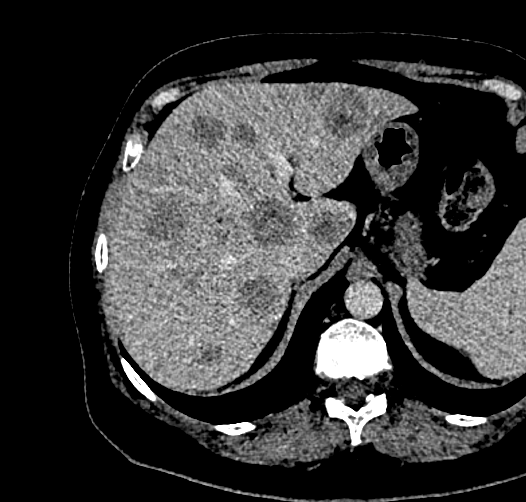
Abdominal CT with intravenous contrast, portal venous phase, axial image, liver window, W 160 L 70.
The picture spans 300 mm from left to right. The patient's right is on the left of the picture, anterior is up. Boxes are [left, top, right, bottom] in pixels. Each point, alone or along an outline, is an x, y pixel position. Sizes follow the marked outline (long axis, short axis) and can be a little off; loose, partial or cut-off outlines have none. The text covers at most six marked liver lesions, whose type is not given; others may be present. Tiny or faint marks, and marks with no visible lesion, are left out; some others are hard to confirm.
There are eight marked areas on this slice; they are parts of six liver lesions. (1) 41 by 30 mm hypoattenuating mass in the left lobe, abutting the liver capsule, outline 310,84 321,85 330,90 348,86 361,91 368,110 368,118 364,127 359,132 346,137 337,137 330,133 324,125 322,101 310,99 306,96 305,88. (2) Rounded hypoattenuating lesion, 29 by 27 mm, in the liver, outline 267,197 273,197 283,202 293,213 295,221 294,233 285,243 262,244 257,241 253,235 248,221 249,213 258,201. (3) Round hypoattenuating lesion, 24 by 23 mm, in the right lobe, outline 258,276 267,278 275,286 278,294 278,300 273,310 265,316 254,315 241,303 238,297 238,287 240,284. (4a) 24 by 22 mm rounded hypoattenuating part in the right lobe, outline 169,201 176,202 179,205 184,213 187,224 181,236 178,238 156,238 150,235 146,230 148,219 158,205. (5) Hypoattenuating lesion, in the liver, subcapsular, at (326, 227). (4b) Hypoattenuating part, 22 by 20 mm, in the liver, outline 198,114 210,115 219,120 225,127 225,136 216,146 211,148 204,147 195,143 189,137 190,122. Lesion 1's attenuation is about 55 HU; the adjacent liver is about 75 HU.